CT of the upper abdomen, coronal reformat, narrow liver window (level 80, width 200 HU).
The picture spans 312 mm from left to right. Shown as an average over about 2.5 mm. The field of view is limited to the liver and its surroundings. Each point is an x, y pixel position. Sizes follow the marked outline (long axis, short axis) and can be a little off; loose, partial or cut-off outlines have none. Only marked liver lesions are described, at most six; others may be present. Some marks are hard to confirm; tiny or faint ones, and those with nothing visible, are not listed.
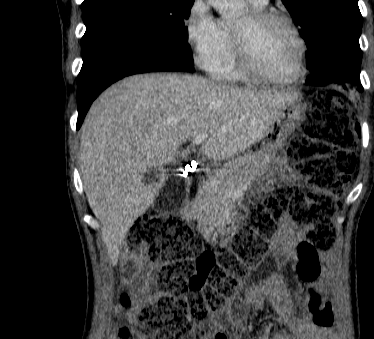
There is a hypoattenuating focal lesion in the liver. It measures about 45 HU against about 85 HU in the liver around it. Location on the image: (152, 177).